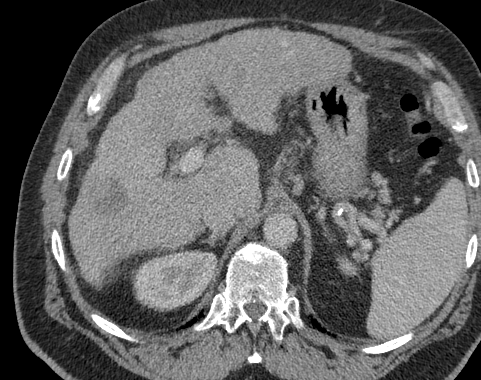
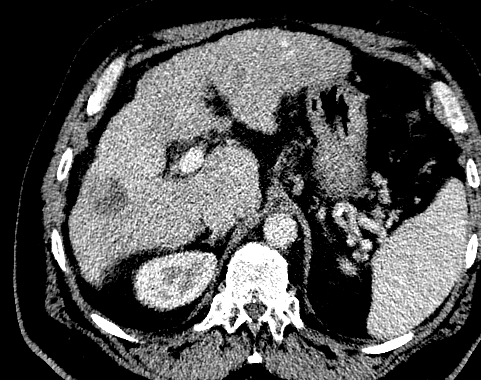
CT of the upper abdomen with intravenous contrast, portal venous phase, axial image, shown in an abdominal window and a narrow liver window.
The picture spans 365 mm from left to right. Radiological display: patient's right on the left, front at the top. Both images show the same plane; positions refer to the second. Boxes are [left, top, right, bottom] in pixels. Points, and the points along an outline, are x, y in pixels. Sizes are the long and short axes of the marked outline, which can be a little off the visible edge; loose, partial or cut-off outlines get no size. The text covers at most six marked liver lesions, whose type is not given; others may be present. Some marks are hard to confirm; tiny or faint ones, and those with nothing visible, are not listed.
On this image: A hypoattenuating mass is seen in the right liver lobe. Its attenuation is about 50 HU; the adjacent liver is about 75 HU. It lies at (107, 197).
Summary: Hypoattenuating mass in the right liver lobe on this slice.